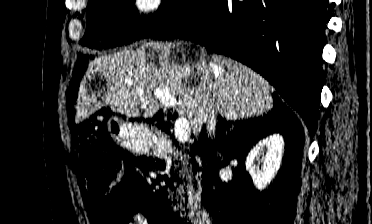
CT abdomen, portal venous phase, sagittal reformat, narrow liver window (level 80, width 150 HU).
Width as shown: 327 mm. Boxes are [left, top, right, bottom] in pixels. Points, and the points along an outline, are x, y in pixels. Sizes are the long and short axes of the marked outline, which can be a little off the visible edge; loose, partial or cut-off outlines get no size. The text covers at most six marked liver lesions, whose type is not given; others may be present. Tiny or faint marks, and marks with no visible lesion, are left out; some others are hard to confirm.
FINDINGS: There are four marked areas on this plane; they are parts of three liver lesions. (1a) Poorly enhancing, hypoattenuating part in the liver, subcapsular, 45 by 30 mm overall, outline 176,41 190,41 191,43 196,43 200,46 200,57 194,66 201,74 200,84 197,88 187,90 183,86 184,77 189,75 193,68 188,67 187,65 185,67 182,65 177,65 171,61 167,55 169,46. (2) 28 by 20 mm oval poorly enhancing, hypoattenuating lesion mostly in the left hepatic lobe, outline 96,72 99,72 100,74 104,75 107,79 108,90 104,97 103,102 97,102 94,98 89,96 87,94 85,86 86,79 88,78 89,75 95,74. (1b) 23 by 16 mm ovoid hypoattenuating, poorly enhancing part in the liver, outline 148,44 152,44 153,46 156,46 157,48 161,48 162,50 161,63 159,67 153,67 146,59 144,48. (3) Hypoattenuating lesion in the liver, at (140, 110). Part 1a is hypoattenuating to the liver parenchyma by about 50 HU (40 versus 90 HU). It may consist of adjoining lesions.
Summary: Multiple liver lesions, up to 4.5 cm here. All are hypoattenuating to the liver.